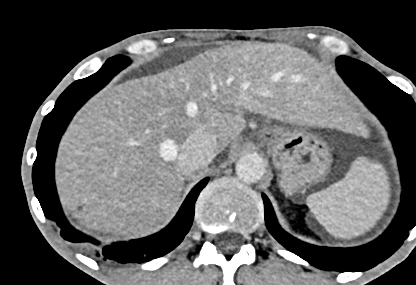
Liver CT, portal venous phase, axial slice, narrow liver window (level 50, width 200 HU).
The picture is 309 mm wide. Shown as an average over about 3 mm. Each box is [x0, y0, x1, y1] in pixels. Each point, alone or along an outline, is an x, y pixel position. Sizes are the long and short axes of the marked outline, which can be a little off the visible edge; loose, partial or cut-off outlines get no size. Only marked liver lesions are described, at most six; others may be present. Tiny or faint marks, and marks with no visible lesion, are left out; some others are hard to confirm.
This slice shows a hypoattenuating focal lesion in the right hepatic lobe, toward the back, about 0.5 cm. It is too small to characterize. It lies within [77, 205, 82, 210].